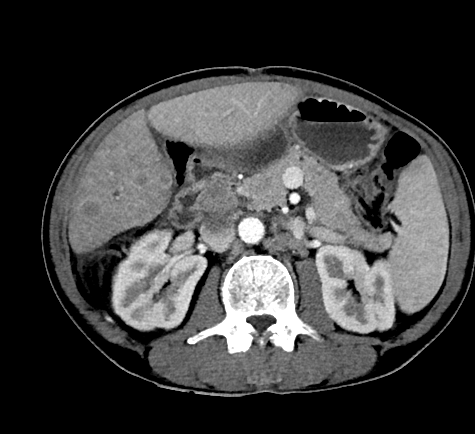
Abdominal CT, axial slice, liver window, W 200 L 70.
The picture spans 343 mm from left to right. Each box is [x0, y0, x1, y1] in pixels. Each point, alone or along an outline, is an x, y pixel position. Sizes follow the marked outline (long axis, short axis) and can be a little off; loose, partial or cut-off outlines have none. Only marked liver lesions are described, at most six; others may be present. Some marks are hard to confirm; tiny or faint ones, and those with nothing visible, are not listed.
Findings: This slice shows a mildly hypoattenuating lesion in the right lobe, about 12 by 10 mm. It is hypoattenuating to the liver parenchyma by about 10 HU (60 versus 70 HU). Location on the image: [82, 203, 98, 216].
Conclusion: Mildly hypoattenuating lesion, 1.2 cm, in the right lobe.